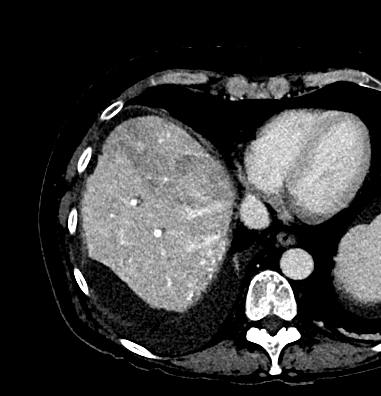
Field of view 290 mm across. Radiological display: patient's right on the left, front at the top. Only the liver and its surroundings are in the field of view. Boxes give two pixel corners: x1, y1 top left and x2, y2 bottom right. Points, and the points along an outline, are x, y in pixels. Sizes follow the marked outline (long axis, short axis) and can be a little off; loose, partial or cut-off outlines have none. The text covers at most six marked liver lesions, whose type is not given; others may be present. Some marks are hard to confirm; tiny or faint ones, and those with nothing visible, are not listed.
Portal venous liver CT, axial image, liver window.
{"findings": "Large faintly hypoattenuating mass lesion mainly in the right lobe.", "appearance": "It measures about 110 HU against about 125 HU in the liver around it.", "position": "(147, 146).", "impression": "Large faintly hypoattenuating mass lesion mainly in the right lobe on this slice."}